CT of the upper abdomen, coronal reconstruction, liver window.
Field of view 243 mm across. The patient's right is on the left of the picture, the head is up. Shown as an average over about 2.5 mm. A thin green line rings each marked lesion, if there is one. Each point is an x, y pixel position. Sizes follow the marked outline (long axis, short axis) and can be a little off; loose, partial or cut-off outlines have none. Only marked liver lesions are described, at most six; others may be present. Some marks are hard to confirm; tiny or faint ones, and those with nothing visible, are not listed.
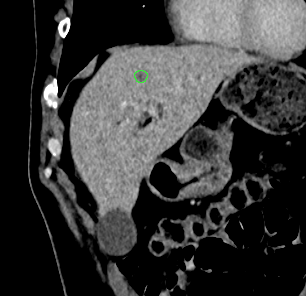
- Findings: This plane shows a round hypoattenuating lesion in the liver, about 10 by 9 mm.
- Appearance: It is hypoattenuating to the liver parenchyma by about 35 HU (50 versus 85 HU).
- Impression: Round hypoattenuating lesion, 1.0 cm, in the liver.